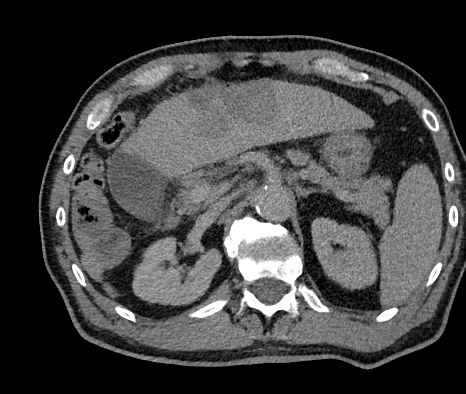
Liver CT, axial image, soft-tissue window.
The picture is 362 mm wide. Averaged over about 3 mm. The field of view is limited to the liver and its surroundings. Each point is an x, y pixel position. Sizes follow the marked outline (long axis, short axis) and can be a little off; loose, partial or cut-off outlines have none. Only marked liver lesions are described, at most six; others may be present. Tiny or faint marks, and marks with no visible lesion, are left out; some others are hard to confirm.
This slice shows a lobulated hypoattenuating mass mostly in the left hepatic lobe, abutting the liver capsule, about 72 x 45 mm overall. It is hypoattenuating to the liver parenchyma by about 25 HU (45 versus 70 HU). It could be a cluster of lesions or two adjacent lesions that have merged.